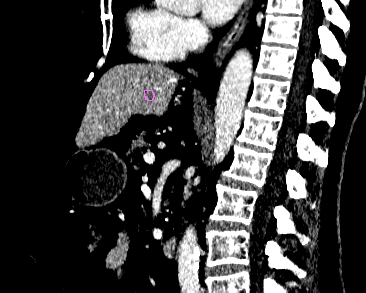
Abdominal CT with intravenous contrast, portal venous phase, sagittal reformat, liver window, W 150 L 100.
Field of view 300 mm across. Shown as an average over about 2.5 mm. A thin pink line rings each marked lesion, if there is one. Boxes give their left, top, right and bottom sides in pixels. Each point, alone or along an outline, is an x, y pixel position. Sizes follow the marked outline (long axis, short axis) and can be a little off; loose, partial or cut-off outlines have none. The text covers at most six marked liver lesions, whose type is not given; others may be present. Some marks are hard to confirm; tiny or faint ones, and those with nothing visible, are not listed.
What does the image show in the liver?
Hypoattenuating lesion in the liver, about 8 mm. At this size it is too small to characterize.